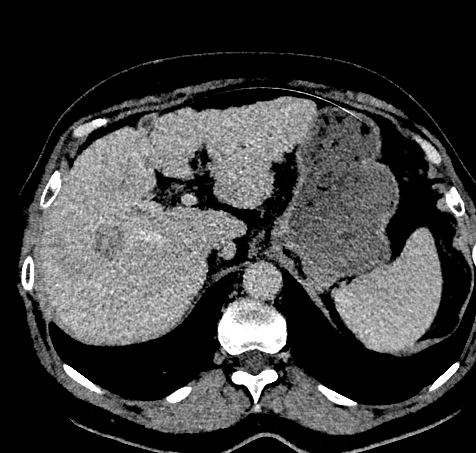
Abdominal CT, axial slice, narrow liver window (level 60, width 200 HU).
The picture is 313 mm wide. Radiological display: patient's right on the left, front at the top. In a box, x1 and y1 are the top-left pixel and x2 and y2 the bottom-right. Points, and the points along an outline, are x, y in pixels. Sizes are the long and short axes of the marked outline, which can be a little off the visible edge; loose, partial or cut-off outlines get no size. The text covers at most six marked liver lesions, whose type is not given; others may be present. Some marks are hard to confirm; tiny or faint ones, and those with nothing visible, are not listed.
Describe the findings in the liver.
This slice shows a round hypoattenuating focal lesion in the right hepatic lobe, about 2.3 x 2.0 cm.
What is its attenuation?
It is hypoattenuating to the liver parenchyma by about 25 HU (60 versus 85 HU).
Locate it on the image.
It lies within x1=94 y1=226 x2=123 y2=258.